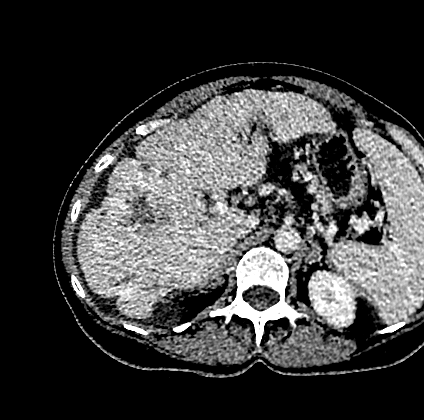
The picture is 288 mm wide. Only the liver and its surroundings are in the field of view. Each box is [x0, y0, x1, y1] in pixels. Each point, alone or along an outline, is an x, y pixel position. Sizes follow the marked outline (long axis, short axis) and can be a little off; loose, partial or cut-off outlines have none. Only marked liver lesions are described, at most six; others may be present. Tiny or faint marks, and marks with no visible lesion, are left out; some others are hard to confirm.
Portal venous liver CT, axial slice, liver window, W 150 L 70.
Findings: A hypoattenuating lesion is seen in the right hepatic lobe. It is hypoattenuating to the liver parenchyma by about 35 HU (65 versus 100 HU). It enhances only in part, measuring from about 30 to 100 HU. Position: (145, 215).
IMPRESSION: Hypoattenuating lesion in the right hepatic lobe.